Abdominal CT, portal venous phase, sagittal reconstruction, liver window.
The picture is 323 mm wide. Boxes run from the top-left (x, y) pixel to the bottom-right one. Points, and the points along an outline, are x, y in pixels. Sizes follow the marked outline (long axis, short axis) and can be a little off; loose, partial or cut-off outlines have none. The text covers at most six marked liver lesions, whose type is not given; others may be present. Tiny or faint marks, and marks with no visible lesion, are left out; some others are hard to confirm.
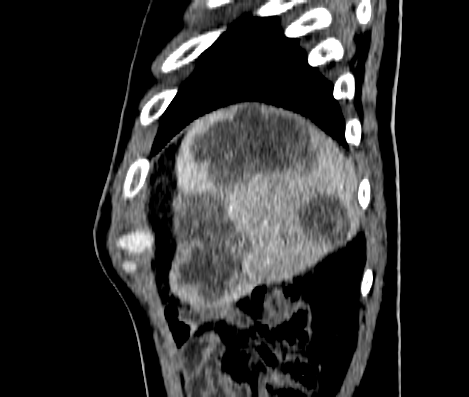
This plane shows three marked areas, which belong to two liver lesions. (1a) Hypoattenuating part, 88 x 57 mm, in the right hepatic lobe, subcapsular, outline 243,104 254,104 260,110 287,110 288,116 299,116 299,124 304,125 309,133 315,154 311,167 308,170 288,167 271,176 254,173 238,185 217,182 207,161 193,159 189,145 196,133 205,131 220,119 230,119. (1b) Poorly enhancing, hypoattenuating part, 78 x 56 mm, in the right lobe, outline 180,194 218,194 224,200 228,217 234,220 239,231 249,238 250,251 242,255 242,272 248,278 247,283 237,283 228,295 223,295 218,301 206,301 191,286 185,286 177,280 175,264 179,244 175,234 174,212. (2) 38 x 36 mm hypoattenuating lesion in the right lobe, outline 316,194 330,194 331,197 336,197 345,206 349,220 349,231 342,243 336,243 335,246 315,246 303,231 298,219 299,209 311,197 315,197. Part 1a measures about 25 HU against about 80 HU in the liver around it.